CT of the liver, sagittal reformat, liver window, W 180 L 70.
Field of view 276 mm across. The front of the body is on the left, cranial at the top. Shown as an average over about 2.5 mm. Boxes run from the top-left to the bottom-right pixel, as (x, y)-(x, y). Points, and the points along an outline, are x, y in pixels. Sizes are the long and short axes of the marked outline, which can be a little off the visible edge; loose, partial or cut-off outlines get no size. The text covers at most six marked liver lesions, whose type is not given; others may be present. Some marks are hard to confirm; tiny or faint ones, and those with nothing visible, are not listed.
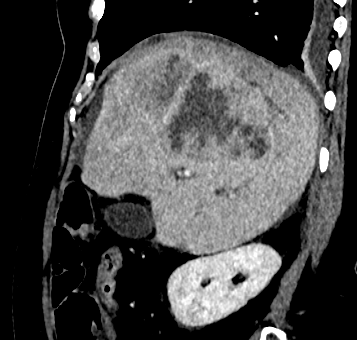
Large hypoattenuating lesion mostly in the right hepatic lobe. It measures about 50 HU against about 90 HU in the liver around it. Its attenuation is heterogeneous, from about 25 to 85 HU. It may consist of adjoining lesions. Position: (205, 124).